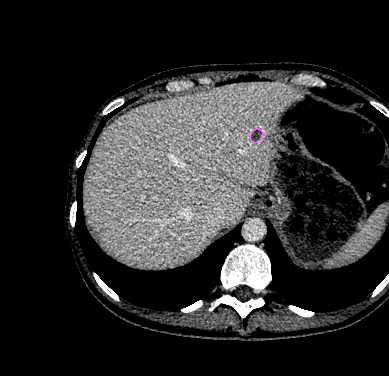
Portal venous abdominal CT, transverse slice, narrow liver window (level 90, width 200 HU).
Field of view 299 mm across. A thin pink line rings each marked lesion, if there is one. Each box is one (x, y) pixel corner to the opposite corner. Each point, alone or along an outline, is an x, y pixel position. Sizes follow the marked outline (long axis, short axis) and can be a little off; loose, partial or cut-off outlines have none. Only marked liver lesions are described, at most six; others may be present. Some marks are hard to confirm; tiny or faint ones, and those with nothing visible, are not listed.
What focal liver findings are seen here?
Hypoattenuating focal lesion in the left liver lobe, about 10 by 8 mm.
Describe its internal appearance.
It measures about 40 HU against about 105 HU in the liver around it. Its margin is well defined.